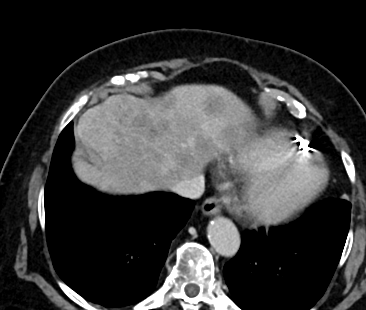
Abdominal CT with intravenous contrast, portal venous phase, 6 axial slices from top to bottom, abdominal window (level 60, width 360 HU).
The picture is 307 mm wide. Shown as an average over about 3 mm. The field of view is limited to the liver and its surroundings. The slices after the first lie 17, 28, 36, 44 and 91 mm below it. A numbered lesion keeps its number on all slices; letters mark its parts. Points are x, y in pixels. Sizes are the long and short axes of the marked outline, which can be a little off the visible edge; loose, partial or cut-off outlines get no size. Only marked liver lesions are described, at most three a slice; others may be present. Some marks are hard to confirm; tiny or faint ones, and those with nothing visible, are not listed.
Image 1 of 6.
There are five marked areas on this slice; they are parts of two liver lesions. (1a) Faintly hypoattenuating part, mainly in the left lobe, at (151, 125). It is larger on the slices below. (2) Lobulated hypoattenuating lesion, 38 x 18 mm overall, in the left lobe, at (204, 146). (1b) Round hypoattenuating part in the left hepatic lobe, at (215, 105). It is larger on the slices below. Part 1a measures about 80 HU against about 95 HU in the liver around it. It may consist of adjoining lesions.
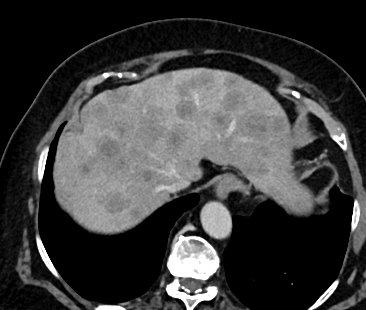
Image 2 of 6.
This slice shows at least eight marked areas, which belong to at least four liver lesions. (1a) Large faintly hypoattenuating part, in the left hepatic lobe, at (245, 110). (1b) Large lobulated faintly hypoattenuating part, in the liver, subcapsular, at (119, 107). (3) 33 x 21 mm hypoattenuating mass lesion in the liver, at (109, 149). Part 1a is hypoattenuating to the liver parenchyma by about 15 HU (80 versus 95 HU). It could be a cluster of lesions or two adjacent lesions that have merged.
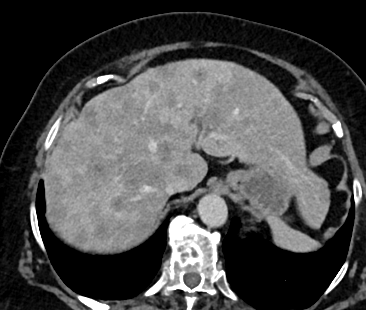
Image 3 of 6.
There are at least eight marked areas on this slice; they are parts of at least five liver lesions. (1a) Large part in the liver, at (119, 107). (1b) Large mildly hypoattenuating part in the right liver lobe, at (101, 230). (4) Round hypoattenuating lesion, 17 x 16 mm, in the right lobe, at (96, 168).
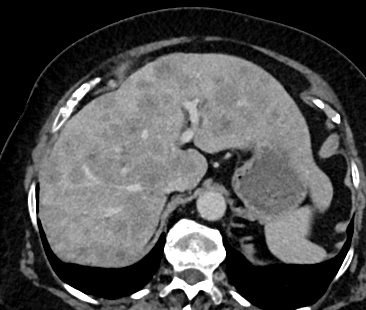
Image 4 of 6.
There are at least eight marked areas on this slice; they are parts of at least six liver lesions. (1a) Large slightly hypoattenuating part in the liver, at (153, 108). (1b) Large mildly hypoattenuating part in the left liver lobe, subcapsular, at (242, 94). (1c) Hypoattenuating part, in the right liver lobe, posteriorly, subcapsular, at (109, 256). Part 1a is hypoattenuating to the liver parenchyma by about 15 HU (80 versus 95 HU). Its outline is notched, as when neighboring lesions touch.
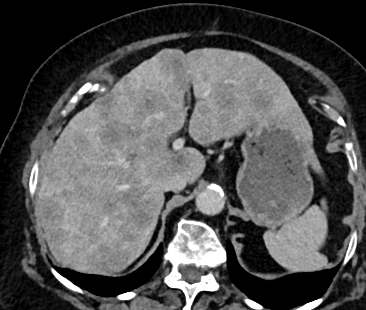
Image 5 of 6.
There are at least nine marked areas on this slice; they are parts of at least three liver lesions. (1a) Large part with heterogeneous contrast enhancement, in the left hepatic lobe, at (242, 89). (1b) Large hypoattenuating part in the liver, at (158, 108). (1c) Hypoattenuating part, mostly in the right hepatic lobe, at (132, 212).
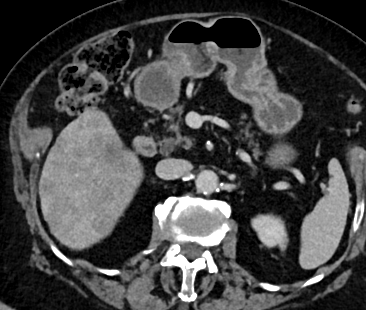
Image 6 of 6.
At least five marked liver lesions are seen on this slice. (5) Hypoattenuating lesion, mostly in the right hepatic lobe, at (107, 150). (6) Rounded hypoattenuating lesion, 17 x 16 mm, in the right hepatic lobe, posteriorly, abutting the liver capsule, at (102, 224). (7) Rounded hypoattenuating lesion, in the right lobe, at (48, 187). It is larger on the slices below. Lesion 5 is hypoattenuating to the liver parenchyma by about 20 HU (70 versus 90 HU). Its outline is notched, as when neighboring lesions touch.
IMPRESSION: The scan holds more than 15 marked liver lesions in both lobes.